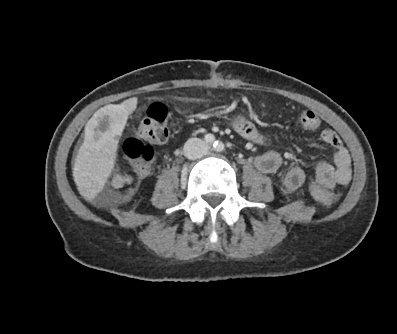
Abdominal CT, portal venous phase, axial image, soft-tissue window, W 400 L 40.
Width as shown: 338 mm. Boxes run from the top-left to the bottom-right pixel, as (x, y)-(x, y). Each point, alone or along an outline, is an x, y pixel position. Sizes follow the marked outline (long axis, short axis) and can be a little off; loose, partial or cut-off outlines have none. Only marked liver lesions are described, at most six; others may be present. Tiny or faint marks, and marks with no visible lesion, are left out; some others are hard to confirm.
Findings: A lesion with heterogeneous enhancement is seen in the right liver lobe, toward the front; it measures about 3.7 x 2.4 cm on this slice. It enhances only in part, measuring from about 35 to 125 HU. Location on the image: (88, 106)-(124, 142).
Conclusion: Lesion with heterogeneous enhancement, 3.7 cm, in the right liver lobe.